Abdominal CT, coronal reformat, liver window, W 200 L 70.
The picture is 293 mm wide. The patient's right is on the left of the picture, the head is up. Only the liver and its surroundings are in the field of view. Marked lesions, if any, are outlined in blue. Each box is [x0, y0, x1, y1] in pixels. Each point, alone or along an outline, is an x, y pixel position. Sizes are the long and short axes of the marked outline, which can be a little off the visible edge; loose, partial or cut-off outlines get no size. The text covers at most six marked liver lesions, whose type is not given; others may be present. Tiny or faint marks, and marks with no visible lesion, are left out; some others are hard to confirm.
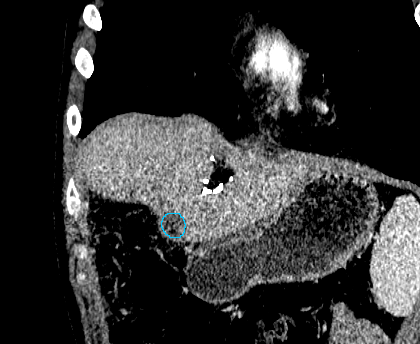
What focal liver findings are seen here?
Hypoattenuating focal lesion in the liver, about 17 by 15 mm.
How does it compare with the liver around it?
Its attenuation is about 35 HU; the adjacent liver is about 85 HU.